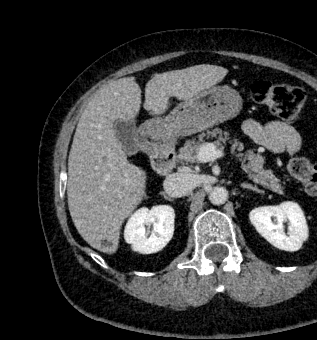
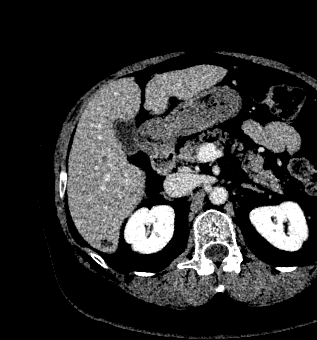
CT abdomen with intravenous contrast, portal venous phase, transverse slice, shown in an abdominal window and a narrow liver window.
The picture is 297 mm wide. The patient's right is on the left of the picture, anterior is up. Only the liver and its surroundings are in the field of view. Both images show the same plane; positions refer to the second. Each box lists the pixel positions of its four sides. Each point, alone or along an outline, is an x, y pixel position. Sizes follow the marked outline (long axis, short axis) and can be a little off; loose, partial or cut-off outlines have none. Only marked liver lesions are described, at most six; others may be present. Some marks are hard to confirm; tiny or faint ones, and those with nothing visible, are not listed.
Findings: This slice shows two marked liver lesions. (1) Oval hypoattenuating lesion, 12 by 9 mm, in the right hepatic lobe, toward the back, within left=101, top=239, right=112, bottom=247. (2) Hypoattenuating lesion, 5 mm, in the right liver lobe, within left=102, top=157, right=106, bottom=160. At this size, lesion 2 is too small to characterize. Lesion 1 is hypoattenuating to the liver parenchyma by about 70 HU (20 versus 90 HU). Its margin is well defined.
Conclusion: Multiple liver lesions in the right lobe, up to 1.2 cm here.